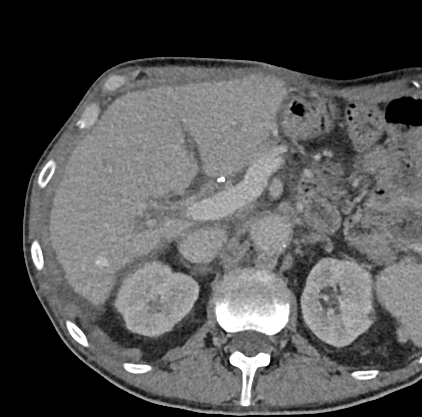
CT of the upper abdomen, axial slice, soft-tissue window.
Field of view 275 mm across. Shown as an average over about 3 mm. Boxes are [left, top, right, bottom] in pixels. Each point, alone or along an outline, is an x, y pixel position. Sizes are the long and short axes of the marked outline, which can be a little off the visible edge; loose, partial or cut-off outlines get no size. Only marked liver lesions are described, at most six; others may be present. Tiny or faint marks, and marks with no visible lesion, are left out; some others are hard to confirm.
There is a hyperattenuating lesion in the right hepatic lobe, posteriorly. Location on the image: (100, 262).